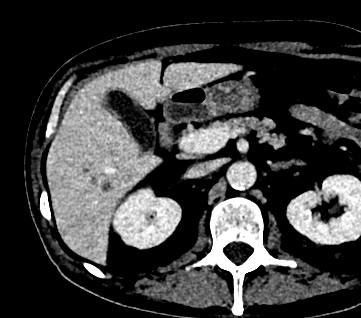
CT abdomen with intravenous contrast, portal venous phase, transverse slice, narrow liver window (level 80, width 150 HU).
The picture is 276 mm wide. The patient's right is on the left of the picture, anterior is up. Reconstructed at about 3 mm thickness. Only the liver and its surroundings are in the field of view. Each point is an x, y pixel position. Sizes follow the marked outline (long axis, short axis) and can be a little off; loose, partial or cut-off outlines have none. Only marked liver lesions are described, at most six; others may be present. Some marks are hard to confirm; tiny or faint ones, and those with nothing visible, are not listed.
A hypoattenuating focal lesion is seen in the right lobe; it measures about 6 mm on this slice. It lies at (106, 186).